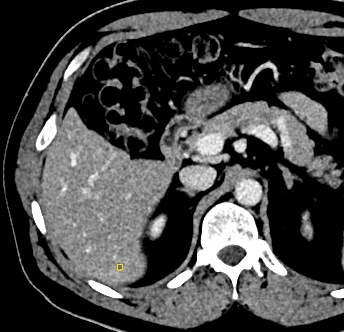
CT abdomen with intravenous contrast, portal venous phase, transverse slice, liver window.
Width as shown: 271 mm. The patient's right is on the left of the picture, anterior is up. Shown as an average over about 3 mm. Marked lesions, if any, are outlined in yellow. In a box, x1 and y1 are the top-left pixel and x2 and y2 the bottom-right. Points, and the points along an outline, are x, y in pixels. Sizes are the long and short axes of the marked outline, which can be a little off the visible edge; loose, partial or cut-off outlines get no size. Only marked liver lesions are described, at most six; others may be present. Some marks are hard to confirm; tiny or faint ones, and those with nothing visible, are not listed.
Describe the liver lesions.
This slice shows a hypoattenuating lesion in the right hepatic lobe, toward the back, about 0.4 cm. It is too small to characterize.